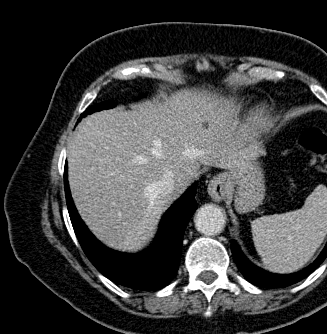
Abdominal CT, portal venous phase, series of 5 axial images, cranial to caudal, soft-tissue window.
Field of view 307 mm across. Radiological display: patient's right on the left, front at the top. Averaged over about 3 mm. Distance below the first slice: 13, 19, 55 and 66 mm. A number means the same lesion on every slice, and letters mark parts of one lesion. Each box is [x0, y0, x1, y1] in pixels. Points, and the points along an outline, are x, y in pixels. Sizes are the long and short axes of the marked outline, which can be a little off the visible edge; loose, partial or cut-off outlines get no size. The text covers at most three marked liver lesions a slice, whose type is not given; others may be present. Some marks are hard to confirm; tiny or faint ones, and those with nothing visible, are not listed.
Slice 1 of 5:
(1) This slice shows a hypoattenuating lesion in the left liver lobe, about 0.7 cm. At this size it is too small to characterize. It lies within [202, 122, 208, 128].
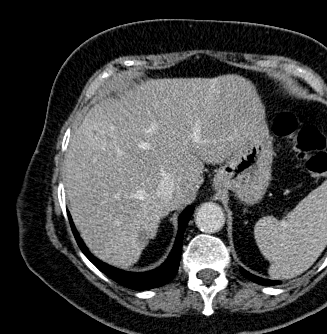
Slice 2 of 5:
(2) Hypoattenuating lesion in the right hepatic lobe, posteriorly, subcapsular, about 1.4 x 1.3 cm. It measures about 40 HU against about 90 HU in the liver around it. Position: [137, 229, 151, 242].
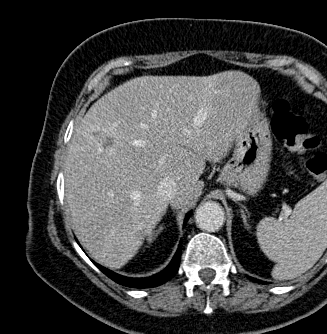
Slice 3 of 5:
At least two marked liver lesions are seen on this slice. (3) Round poorly enhancing, hypoattenuating lesion, 1.3 x 1.1 cm, in the right lobe, within [102, 136, 113, 148]. (4) Hypoattenuating focal lesion in the right lobe, at (97, 134). Lesion 3's attenuation is about 45 HU; the adjacent liver is about 95 HU.
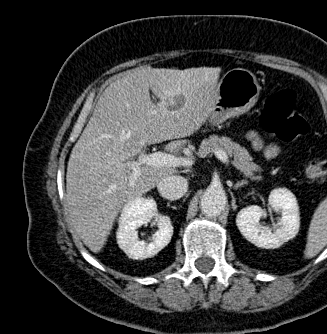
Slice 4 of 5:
(5) This slice shows an ovoid poorly enhancing, hypoattenuating focal lesion in the left liver lobe, about 1.9 x 1.4 cm. Its attenuation is about 50 HU; the adjacent liver is about 90 HU. It lies within [166, 94, 184, 110].
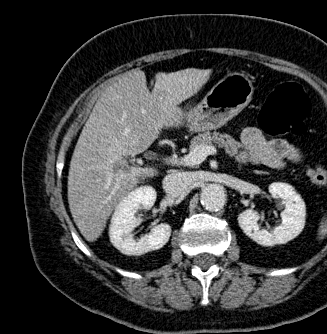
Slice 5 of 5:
(6) Ovoid poorly enhancing, hypoattenuating lesion in the right lobe, about 1.5 x 1.0 cm. It measures about 50 HU against about 100 HU in the liver around it. It lies within [113, 162, 128, 171].
Summary: Six marked liver lesions are seen on these slices in both lobes.